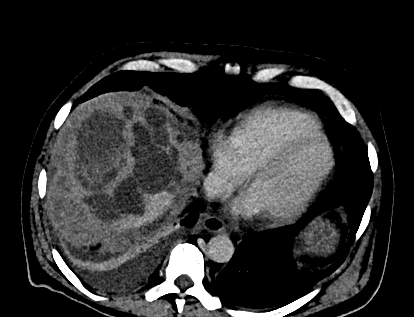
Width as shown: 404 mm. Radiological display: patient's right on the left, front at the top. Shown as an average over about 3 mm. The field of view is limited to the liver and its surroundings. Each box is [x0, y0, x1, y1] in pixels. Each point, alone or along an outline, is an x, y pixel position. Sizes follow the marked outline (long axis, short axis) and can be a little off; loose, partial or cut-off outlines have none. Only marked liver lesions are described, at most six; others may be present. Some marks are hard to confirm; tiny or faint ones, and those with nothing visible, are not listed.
CT abdomen, portal venous phase, axial image, narrow liver window (level 70, width 180 HU).
Description: This slice shows four marked areas that join into one lesion outside it. (1a) Large hypoattenuating part, in the liver, at (100, 143). It is larger on the slices below. (1b) Hypoattenuating part in the left lobe, at (184, 133). It is larger on the slices below. (1c) Hypoattenuating part in the liver, at (128, 112). It is larger on the slices below. (1d) Slightly hypoattenuating part in the right liver lobe, at (63, 182). This slice passes near its upper end. Part 1a is hypoattenuating to the liver parenchyma by about 35 HU (20 versus 55 HU). Its outline is notched, as when neighboring lesions touch.